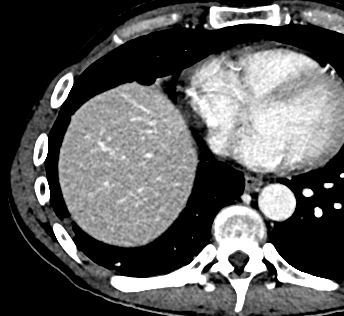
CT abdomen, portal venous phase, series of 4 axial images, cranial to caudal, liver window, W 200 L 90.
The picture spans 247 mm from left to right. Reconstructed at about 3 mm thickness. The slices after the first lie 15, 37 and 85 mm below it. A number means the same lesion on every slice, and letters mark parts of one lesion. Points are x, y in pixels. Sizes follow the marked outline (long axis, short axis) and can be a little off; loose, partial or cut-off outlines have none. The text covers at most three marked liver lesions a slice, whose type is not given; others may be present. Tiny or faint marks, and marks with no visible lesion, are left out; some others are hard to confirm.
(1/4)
No marked lesion here.
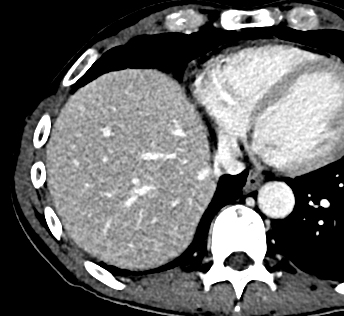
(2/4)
No focal liver lesion is marked on this slice.
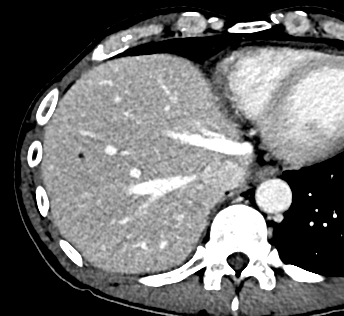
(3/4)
(1) A hypoattenuating lesion is seen in the right lobe; it measures about 5 mm on this slice. It is too small to characterize. It lies at (81, 155).
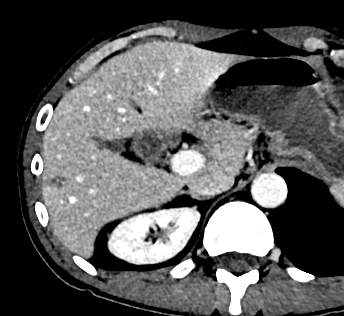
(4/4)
(2) A hypoattenuating lesion is seen in the right liver lobe; it measures about 12 x 9 mm on this slice. Its attenuation is about 75 HU; the adjacent liver is about 115 HU. It lies at (58, 181).
IMPRESSION: The scan holds two marked liver lesions in the right lobe. The largest is 1.3 x 0.9 x 1.0 cm in extent (transverse x anteroposterior x craniocaudal), about 0.56 mL.